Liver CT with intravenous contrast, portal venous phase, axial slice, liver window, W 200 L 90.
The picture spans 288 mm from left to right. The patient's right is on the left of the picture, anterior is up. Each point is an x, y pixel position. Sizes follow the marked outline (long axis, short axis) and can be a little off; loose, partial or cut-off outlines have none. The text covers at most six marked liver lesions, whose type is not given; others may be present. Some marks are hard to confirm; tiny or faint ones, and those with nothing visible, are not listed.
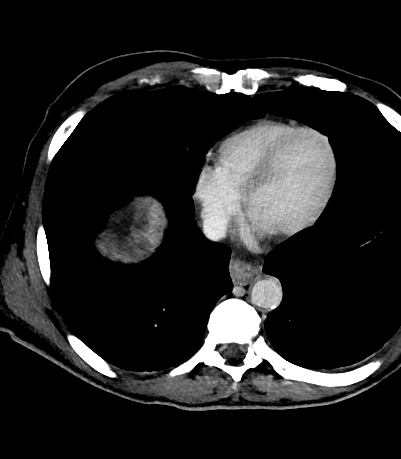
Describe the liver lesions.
A mass lesion is seen mainly in the right lobe, abutting the liver capsule. This slice passes near its upper end.
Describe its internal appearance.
It is partially enhancing, ranging from about 5 to 65 HU.
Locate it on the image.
Location on the image: (124, 236).